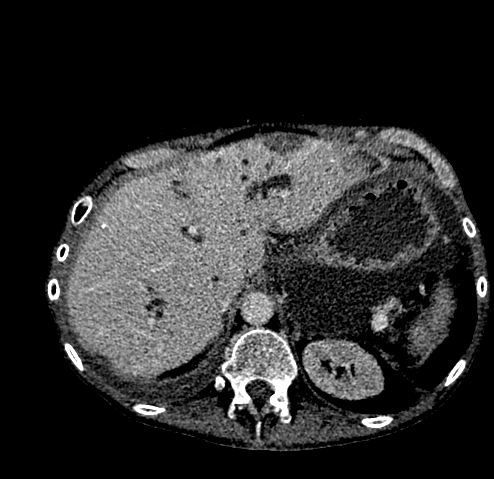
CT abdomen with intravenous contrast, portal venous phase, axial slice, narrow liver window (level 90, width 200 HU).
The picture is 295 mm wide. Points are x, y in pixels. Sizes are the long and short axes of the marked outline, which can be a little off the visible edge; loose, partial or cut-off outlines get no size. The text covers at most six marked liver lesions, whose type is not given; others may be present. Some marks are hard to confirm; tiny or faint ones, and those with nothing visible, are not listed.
{"findings": "At least two marked liver lesions are seen on this slice. (1) 26 x 12 mm poorly enhancing, hypoattenuating lesion in the left lobe, at (277, 143). (2) Poorly enhancing, hypoattenuating lesion in the left hepatic lobe, at (371, 165).", "appearance": "Lesion 1 measures about 55 HU against about 110 HU in the liver around it.", "impression": "Multiple liver lesions in the left lobe."}